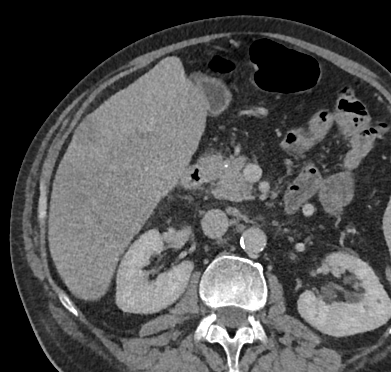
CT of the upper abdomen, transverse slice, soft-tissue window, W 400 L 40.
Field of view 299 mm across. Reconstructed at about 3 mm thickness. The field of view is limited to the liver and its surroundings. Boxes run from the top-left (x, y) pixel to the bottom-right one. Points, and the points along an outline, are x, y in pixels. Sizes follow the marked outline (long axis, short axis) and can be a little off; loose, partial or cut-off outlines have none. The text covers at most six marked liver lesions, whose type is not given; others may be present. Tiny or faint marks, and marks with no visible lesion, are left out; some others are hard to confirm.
There is a hypoattenuating lesion in the right lobe, subcapsular, measuring about 2.1 x 1.9 cm. It measures about 45 HU against about 65 HU in the liver around it. Outline: 88,118 91,118 97,122 100,131 100,138 97,142 94,143 82,143 78,141 76,135 80,125.